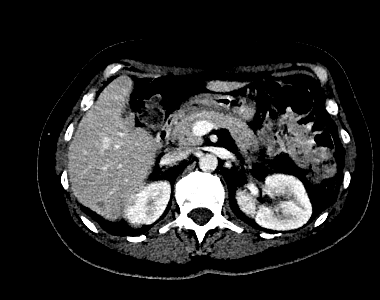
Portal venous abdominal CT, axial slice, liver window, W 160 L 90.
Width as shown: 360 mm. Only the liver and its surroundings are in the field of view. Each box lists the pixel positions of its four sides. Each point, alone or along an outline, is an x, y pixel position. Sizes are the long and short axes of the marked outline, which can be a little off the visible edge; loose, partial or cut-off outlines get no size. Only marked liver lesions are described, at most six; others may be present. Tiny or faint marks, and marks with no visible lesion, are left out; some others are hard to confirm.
Two focal liver lesions are marked on this slice. (1) 12 x 10 mm round poorly enhancing, hypoattenuating lesion in the right liver lobe, toward the front, outline (126, 107) (131, 111) (131, 115) (127, 118) (123, 118) (121, 116) (121, 113) (123, 109). (2) Hypoattenuating focal lesion, 8 mm, in the right liver lobe, posteriorly, outline (101, 201) (103, 202) (104, 205) (102, 208) (99, 208) (97, 207) (97, 203). At this size, lesion 2 is too small to characterize. Lesion 1's attenuation is about 55 HU; the adjacent liver is about 105 HU.